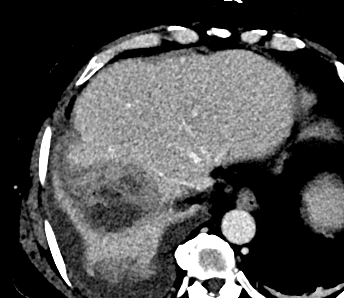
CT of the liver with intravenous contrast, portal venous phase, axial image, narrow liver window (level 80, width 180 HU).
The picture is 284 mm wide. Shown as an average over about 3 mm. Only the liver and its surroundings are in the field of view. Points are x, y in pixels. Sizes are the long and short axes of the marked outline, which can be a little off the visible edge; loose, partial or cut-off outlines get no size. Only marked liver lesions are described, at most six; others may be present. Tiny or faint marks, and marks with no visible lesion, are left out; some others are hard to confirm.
{"findings": "Oval hypoattenuating mass lesion mainly in the right lobe, about 92 by 63 mm.", "appearance": "Its attenuation is about 60 HU; the adjacent liver is about 100 HU. It is partially enhancing, ranging from about 25 to 90 HU.", "impression": "Oval hypoattenuating mass lesion mainly in the right lobe, 9.2 cm on this slice."}